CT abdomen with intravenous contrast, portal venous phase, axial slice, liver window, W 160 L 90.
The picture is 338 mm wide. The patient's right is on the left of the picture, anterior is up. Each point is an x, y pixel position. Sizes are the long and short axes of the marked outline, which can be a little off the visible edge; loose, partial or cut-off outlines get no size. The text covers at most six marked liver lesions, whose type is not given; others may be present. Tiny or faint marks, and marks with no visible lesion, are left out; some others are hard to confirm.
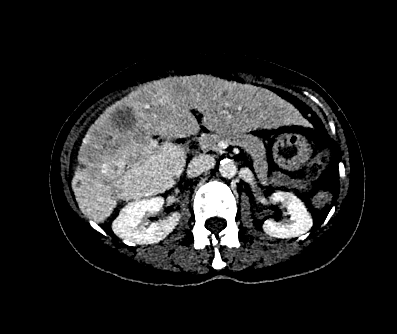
This slice shows three marked liver lesions. (1) Round hypoattenuating lesion, 2.2 x 2.0 cm, in the right liver lobe, anteriorly, at (122, 118). (2) 0.4 cm hypoattenuating focal lesion in the right lobe, at (81, 166). (3) Hypoattenuating lesion, 0.3 cm, in the right liver lobe, at (78, 183). At this size, lesions 2 and 3 are too small to characterize. Lesion 1 is hypoattenuating to the liver parenchyma by about 35 HU (65 versus 100 HU).